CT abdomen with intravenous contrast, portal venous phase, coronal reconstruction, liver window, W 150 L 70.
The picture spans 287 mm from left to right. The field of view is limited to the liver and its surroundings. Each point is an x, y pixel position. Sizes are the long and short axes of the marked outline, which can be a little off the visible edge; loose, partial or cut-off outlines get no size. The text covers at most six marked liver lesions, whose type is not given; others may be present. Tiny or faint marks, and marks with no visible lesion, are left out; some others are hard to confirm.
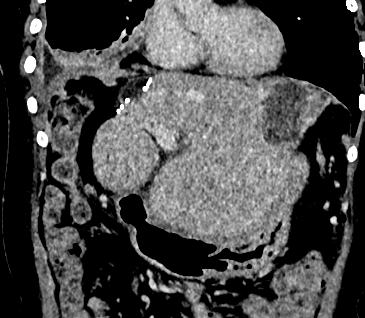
FINDINGS: A poorly enhancing, hypoattenuating mass lesion is seen in the liver. It measures about 45 HU against about 80 HU in the liver around it. It lies at (289, 103).
Impression: Poorly enhancing, hypoattenuating mass lesion in the liver on this plane.